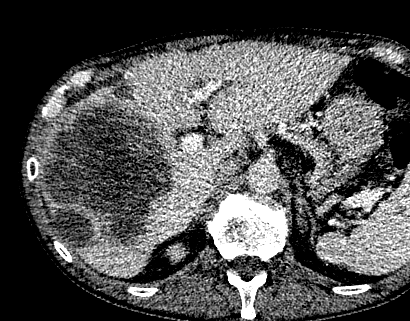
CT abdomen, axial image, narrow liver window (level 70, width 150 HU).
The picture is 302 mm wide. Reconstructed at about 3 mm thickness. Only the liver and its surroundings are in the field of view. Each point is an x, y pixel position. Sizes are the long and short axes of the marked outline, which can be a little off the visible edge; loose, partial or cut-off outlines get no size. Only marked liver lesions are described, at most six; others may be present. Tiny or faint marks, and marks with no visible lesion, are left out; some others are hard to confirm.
- Findings: This slice shows three marked areas, which belong to two liver lesions. (1a) Hypoattenuating part, 10.6 x 9.4 cm, in the right liver lobe, at (108, 160). (1b) 3.5 x 2.6 cm ovoid hypoattenuating part in the right lobe, toward the back, at (74, 228). (2) 1.6 x 1.4 cm hypoattenuating lesion in the right hepatic lobe, toward the front, at (122, 90).
- Appearance: Part 1a's attenuation is about 35 HU; the adjacent liver is about 85 HU.
- Impression: Multiple liver lesions in the right lobe, up to 10.6 cm here. All are hypoattenuating to the liver.